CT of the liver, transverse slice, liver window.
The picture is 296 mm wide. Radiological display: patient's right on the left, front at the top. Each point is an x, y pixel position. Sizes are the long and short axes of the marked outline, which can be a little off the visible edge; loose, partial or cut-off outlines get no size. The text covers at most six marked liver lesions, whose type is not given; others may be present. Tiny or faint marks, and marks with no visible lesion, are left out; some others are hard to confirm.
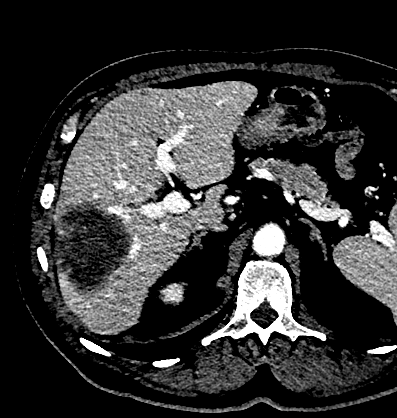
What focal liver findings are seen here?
This slice shows a hypoattenuating lesion in the right liver lobe, about 68 x 57 mm.
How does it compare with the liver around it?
It is hypoattenuating to the liver parenchyma by about 65 HU (35 versus 100 HU).